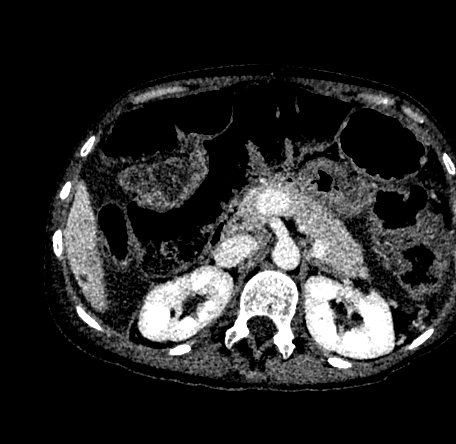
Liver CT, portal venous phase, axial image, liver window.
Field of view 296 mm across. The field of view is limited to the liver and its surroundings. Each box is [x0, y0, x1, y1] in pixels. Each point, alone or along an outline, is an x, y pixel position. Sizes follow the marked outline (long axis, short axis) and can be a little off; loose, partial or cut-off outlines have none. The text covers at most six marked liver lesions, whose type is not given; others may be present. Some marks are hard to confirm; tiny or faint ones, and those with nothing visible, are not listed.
- Findings: A hypoattenuating lesion is seen in the right hepatic lobe, toward the back; it measures about 7 mm on this slice. It is too small to characterize.
- Position: Its edge follows 80,275 85,275 88,278 88,281 86,283 81,282 79,278.
- Impression: Hypoattenuating lesion, 7 mm, in the right hepatic lobe.